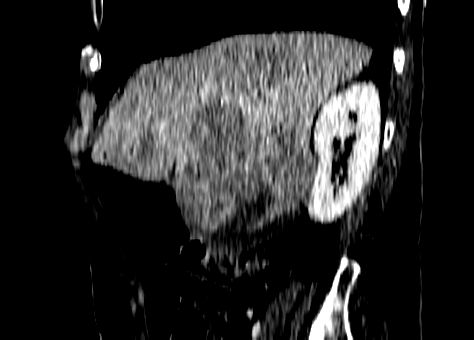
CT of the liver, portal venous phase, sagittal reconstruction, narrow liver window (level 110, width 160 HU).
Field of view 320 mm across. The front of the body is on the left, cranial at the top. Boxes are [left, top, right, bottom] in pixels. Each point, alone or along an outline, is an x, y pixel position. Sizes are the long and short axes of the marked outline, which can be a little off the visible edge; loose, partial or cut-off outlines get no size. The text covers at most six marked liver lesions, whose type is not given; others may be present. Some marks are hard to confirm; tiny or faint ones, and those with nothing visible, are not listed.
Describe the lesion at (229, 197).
Large lobulated hypoattenuating mass in the right hepatic lobe. Its attenuation is about 90 HU; the adjacent liver is about 120 HU. It enhances only in part, measuring from about 35 to 115 HU. It could be a cluster of lesions or two adjacent lesions that have merged.
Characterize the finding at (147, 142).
Hypoattenuating focal lesion in the liver, about 2.1 x 0.8 cm. It measures about 80 HU against about 115 HU in the liver around it.